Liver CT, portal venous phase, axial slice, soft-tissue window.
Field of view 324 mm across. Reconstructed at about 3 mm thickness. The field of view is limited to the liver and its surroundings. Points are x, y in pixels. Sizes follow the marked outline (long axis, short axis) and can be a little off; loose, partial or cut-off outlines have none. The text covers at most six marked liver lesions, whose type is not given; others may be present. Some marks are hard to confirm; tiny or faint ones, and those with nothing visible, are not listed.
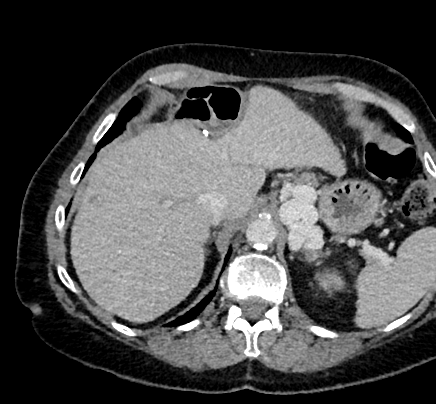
On this image: A hypoattenuating lesion is seen in the right hepatic lobe. This slice passes near its upper end. Location on the image: (93, 198).
Conclusion: Hypoattenuating lesion in the right hepatic lobe.